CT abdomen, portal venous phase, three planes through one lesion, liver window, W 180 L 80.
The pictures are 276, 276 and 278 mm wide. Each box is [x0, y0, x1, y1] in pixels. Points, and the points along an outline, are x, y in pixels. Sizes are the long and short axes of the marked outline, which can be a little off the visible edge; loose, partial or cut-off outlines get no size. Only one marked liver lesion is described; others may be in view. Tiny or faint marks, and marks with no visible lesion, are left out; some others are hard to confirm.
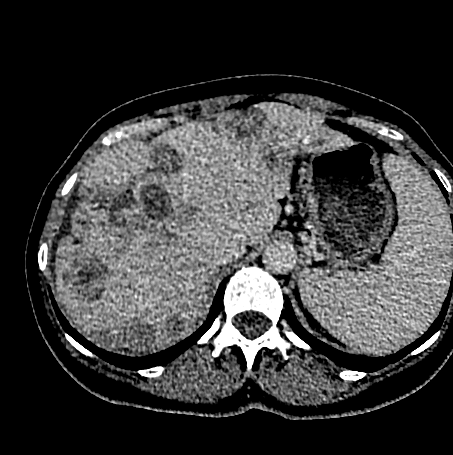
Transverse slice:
This slice shows a rounded hypoattenuating lesion in the right lobe, about 14 x 14 mm. Its attenuation is about 55 HU; the adjacent liver is about 80 HU. Location on the image: [163, 316, 184, 338].
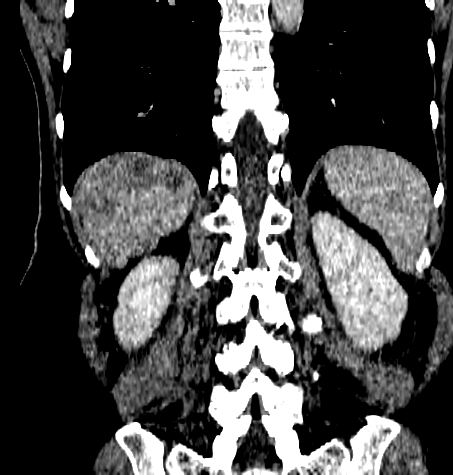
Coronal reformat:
16 x 14 mm. Location on the image: [162, 167, 185, 192].
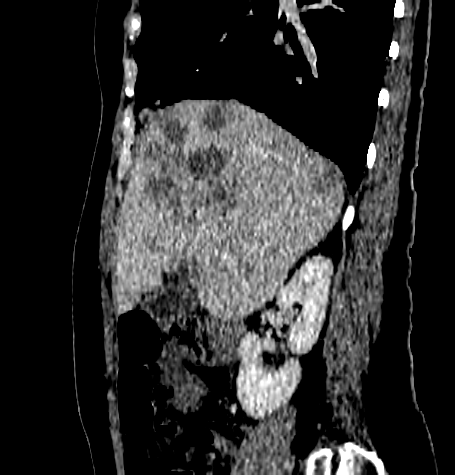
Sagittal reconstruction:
18 x 13 mm. Its bounding box is [315, 167, 338, 192].
Conclusion: The lesion spans 15 mm transverse, 15 mm anteroposterior and 16 mm craniocaudal, volume about 1.5 mL.